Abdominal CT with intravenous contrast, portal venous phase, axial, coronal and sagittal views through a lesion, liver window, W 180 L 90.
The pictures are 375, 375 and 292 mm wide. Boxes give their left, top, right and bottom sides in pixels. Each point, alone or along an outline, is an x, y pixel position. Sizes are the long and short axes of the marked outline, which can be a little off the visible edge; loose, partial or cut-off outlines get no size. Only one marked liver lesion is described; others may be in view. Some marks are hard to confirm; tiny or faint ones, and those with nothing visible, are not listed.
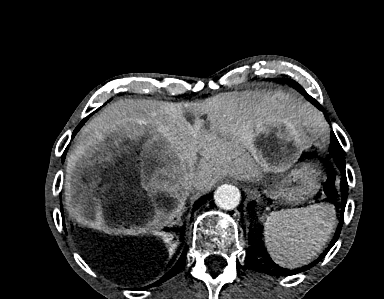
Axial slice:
Round hypoattenuating lesion mostly in the right hepatic lobe, about 11.6 x 10.6 cm. It is hypoattenuating to the liver parenchyma by about 40 HU (55 versus 95 HU). It is partially enhancing, ranging from about 20 to 90 HU. It lies within left=72, top=122, right=187, bottom=232.
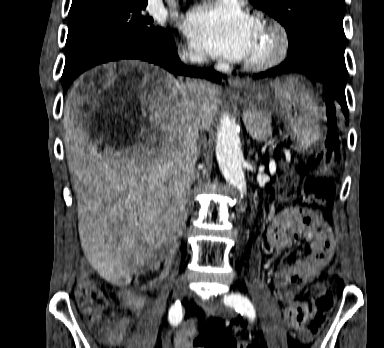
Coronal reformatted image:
Position: (134, 113).
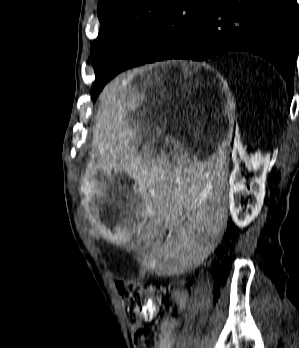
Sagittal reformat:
11.8 x 11.1 cm. Its bounding box is left=115, top=59, right=232, bottom=169.
Summary: Round hypoattenuating lesion mostly in the right hepatic lobe.